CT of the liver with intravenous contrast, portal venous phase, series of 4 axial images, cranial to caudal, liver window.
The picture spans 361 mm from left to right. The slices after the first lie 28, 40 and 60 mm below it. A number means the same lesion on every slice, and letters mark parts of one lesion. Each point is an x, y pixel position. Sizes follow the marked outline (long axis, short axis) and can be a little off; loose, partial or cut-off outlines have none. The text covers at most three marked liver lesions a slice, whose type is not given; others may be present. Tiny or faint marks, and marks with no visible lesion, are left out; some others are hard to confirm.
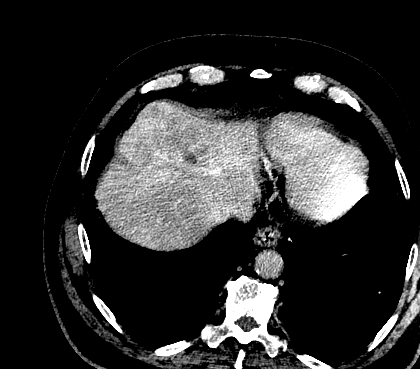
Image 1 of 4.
(1) This slice shows a hypoattenuating mass lesion in the liver. This slice passes near its lower end. It is hypoattenuating to the liver parenchyma by about 20 HU (75 versus 95 HU). It could be a cluster of lesions or two adjacent lesions that have merged. Location on the image: (181, 141).
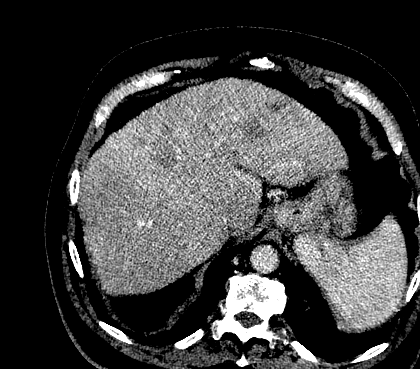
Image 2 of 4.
This slice shows at least two marked liver lesions. (2) Lesion, in the left lobe, at (260, 122). (3) Lesion in the liver, at (164, 161).
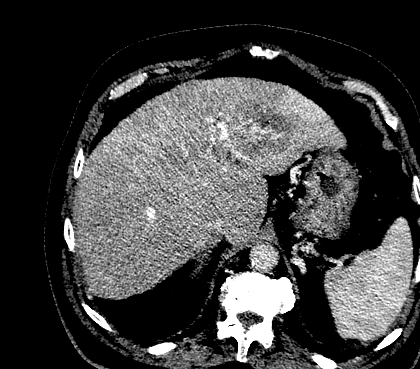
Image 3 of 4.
(2) This slice shows a mildly hypoattenuating lesion in the left hepatic lobe. It is hypoattenuating to the liver parenchyma by about 15 HU (75 versus 90 HU). Position: (259, 129).
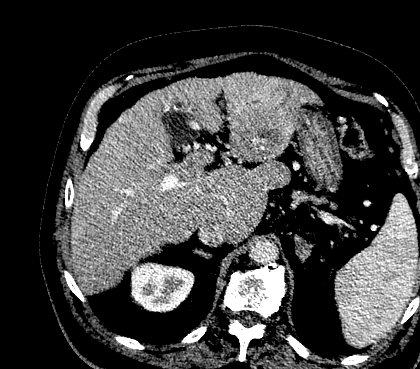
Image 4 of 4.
(2) There is a rounded lesion with heterogeneous contrast enhancement in the left hepatic lobe, measuring about 42 x 38 mm.
Summary: These slices show three marked liver lesions.